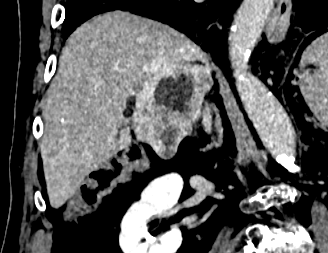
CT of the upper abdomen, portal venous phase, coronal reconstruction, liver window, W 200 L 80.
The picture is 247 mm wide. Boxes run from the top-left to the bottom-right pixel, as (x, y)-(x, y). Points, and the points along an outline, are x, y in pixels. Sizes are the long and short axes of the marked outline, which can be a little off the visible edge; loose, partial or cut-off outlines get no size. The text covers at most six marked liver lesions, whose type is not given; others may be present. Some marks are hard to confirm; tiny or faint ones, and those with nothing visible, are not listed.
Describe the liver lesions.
Large hypoattenuating mass in the right hepatic lobe.
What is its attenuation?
It is hypoattenuating to the liver parenchyma by about 60 HU (50 versus 110 HU). It is partially enhancing, ranging from about 15 to 100 HU.
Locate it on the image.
It lies at (173, 96).